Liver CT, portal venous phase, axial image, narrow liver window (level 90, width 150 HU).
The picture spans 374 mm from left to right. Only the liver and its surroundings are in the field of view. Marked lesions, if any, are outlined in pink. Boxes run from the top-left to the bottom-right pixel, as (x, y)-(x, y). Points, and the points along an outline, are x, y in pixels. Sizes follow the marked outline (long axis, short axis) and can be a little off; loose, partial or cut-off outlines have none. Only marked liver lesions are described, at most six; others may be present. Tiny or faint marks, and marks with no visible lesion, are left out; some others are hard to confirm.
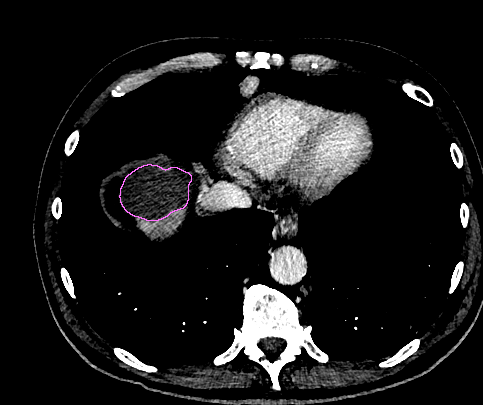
Oval poorly enhancing, hypoattenuating mass mainly in the right lobe, abutting the liver capsule, about 5.7 x 4.2 cm. It is hypoattenuating to the liver parenchyma by about 60 HU (35 versus 95 HU).